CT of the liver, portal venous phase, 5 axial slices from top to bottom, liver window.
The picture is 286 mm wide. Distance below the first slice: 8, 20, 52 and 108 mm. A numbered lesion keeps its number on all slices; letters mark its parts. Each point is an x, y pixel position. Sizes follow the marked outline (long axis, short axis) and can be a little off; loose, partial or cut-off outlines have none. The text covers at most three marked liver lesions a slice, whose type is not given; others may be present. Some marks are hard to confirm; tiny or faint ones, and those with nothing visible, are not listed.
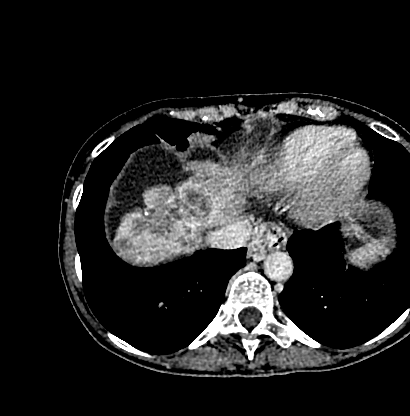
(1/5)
(1) A faintly hypoattenuating lesion is seen in the liver; it measures about 56 by 46 mm on this slice. It measures about 90 HU against about 105 HU in the liver around it. It enhances unevenly, from about 55 to 130 HU.
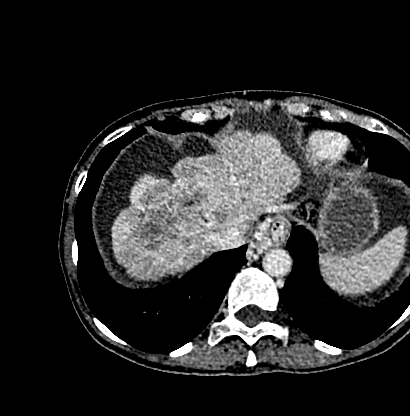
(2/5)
(1) A large slightly hypoattenuating mass lesion is seen in the liver. It measures about 90 HU against about 105 HU in the liver around it. It shows heterogeneous contrast enhancement, from about 55 to 125 HU. Position: (168, 211).
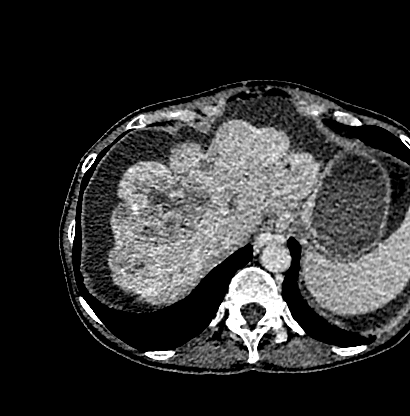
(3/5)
(1) There is a large hypoattenuating mass lesion mainly in the right lobe. Its attenuation is about 85 HU; the adjacent liver is about 105 HU. It enhances unevenly, from about 40 to 125 HU. Location on the image: (159, 208).
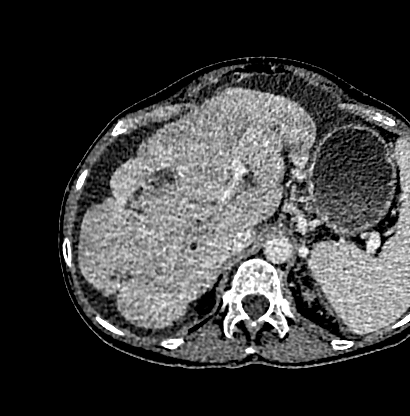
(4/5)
This slice shows at least three marked liver lesions. (1) Hypoattenuating mass lesion, mostly in the right hepatic lobe, at (159, 181). (2) Mildly hypoattenuating lesion in the left lobe, at (237, 132). (3) Hypoattenuating lesion, in the right liver lobe, toward the back, at (119, 276). Lesion 1 measures about 65 HU against about 105 HU in the liver around it. It enhances only in part, measuring from about 25 to 105 HU.
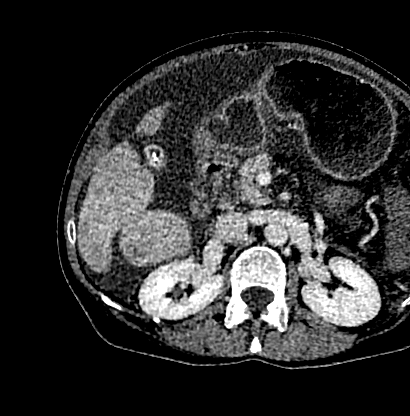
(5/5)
(4) This slice shows a poorly enhancing, hypoattenuating lesion in the right lobe. It measures about 60 HU against about 95 HU in the liver around it. It lies at (137, 253).
Impression: These slices show four marked liver lesions in both lobes.